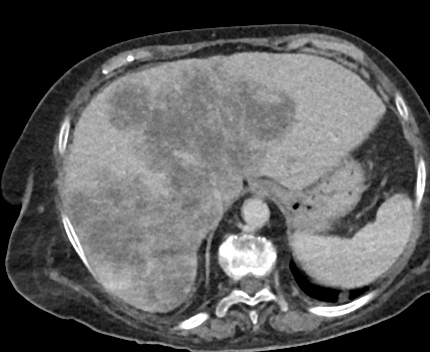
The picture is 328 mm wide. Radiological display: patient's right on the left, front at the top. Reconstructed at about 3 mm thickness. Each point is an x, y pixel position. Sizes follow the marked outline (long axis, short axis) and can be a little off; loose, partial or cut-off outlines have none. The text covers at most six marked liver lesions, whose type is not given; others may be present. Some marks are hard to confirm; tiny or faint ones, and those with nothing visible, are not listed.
Portal venous liver CT, axial image, soft-tissue window.
This slice shows a hypoattenuating lesion in the liver, about 194 by 139 mm overall. Its attenuation is about 60 HU; the adjacent liver is about 110 HU. It enhances only in part, measuring from about 35 to 95 HU. Its outline is notched, as when neighboring lesions touch.